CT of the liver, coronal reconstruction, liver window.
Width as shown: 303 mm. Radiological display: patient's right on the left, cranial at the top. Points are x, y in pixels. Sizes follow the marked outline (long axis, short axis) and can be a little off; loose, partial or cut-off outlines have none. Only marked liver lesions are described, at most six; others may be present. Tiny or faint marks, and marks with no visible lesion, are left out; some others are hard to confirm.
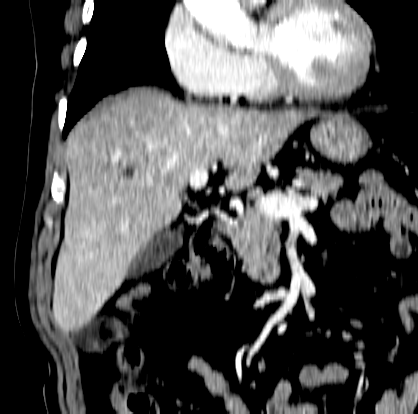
Description: This plane shows an oval hypoattenuating lesion in the right lobe, about 10 x 7 mm. It measures about 25 HU against about 90 HU in the liver around it. It is well circumscribed. Location on the image: (129, 172).
Summary: Oval hypoattenuating lesion in the right lobe, up to 1.0 cm here.